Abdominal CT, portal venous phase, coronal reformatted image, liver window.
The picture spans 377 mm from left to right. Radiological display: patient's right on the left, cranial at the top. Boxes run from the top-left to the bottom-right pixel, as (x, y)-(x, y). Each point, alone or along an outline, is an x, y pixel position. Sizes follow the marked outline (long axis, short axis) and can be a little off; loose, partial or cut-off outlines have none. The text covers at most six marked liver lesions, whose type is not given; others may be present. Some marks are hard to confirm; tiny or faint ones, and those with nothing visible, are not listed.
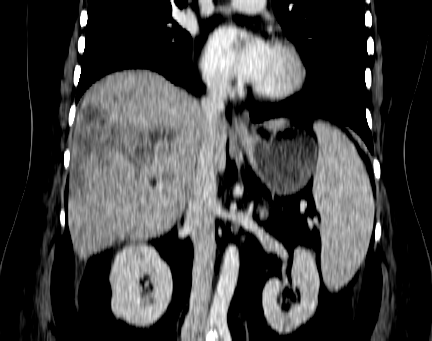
On this image: This plane shows four marked areas, which belong to three liver lesions. (1a) Hypoattenuating part in the right liver lobe, at (141, 151). Only its margin lies in this plane. (1b) Slightly hypoattenuating part, in the right hepatic lobe, at (90, 115). Only its margin lies in this plane. (2) Faintly hypoattenuating lesion in the right hepatic lobe, at (78, 185). (3) Hypoattenuating lesion, 0.7 x 0.5 cm, in the right lobe, within (151, 178)-(156, 185). Part 1a is hypoattenuating to the liver parenchyma by about 25 HU (55 versus 80 HU). Its outline is notched, as when neighboring lesions touch.
Summary: Multiple liver lesions in the right lobe. All are hypoattenuating to the liver.